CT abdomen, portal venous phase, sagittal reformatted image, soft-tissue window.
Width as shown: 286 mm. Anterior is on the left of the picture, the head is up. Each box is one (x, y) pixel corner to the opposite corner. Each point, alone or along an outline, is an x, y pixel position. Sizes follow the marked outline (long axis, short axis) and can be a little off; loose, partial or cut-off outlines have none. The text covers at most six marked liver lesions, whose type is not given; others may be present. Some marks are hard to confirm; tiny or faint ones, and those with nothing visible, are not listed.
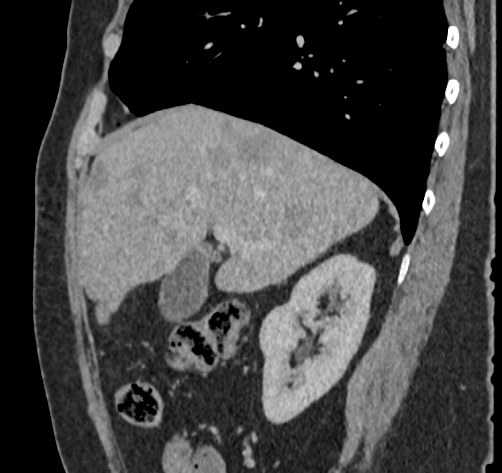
On this image: This plane shows at least seven marked areas, which belong to at least six liver lesions. (1) Hypoattenuating lesion mostly in the right hepatic lobe, at (249, 148). (2) Hypoattenuating focal lesion, in the right liver lobe, at (295, 219). (3) Hypoattenuating lesion, 1.5 x 1.4 cm, in the liver, outline 94,165 102,165 108,172 109,181 106,187 101,190 93,190 86,185 86,174. (4a) Hypoattenuating part, in the liver, at (134, 198). Only its margin lies in this plane. (5) Hypoattenuating lesion, in the liver, subcapsular, at (107, 304). This plane passes near its edge. (6) Hypoattenuating lesion in the right lobe, at (250, 270). This plane passes near its edge. Lesion 1 is hypoattenuating to the liver parenchyma by about 20 HU (65 versus 85 HU). It may consist of adjoining lesions.
Impression: Multiple liver lesions. All are hypoattenuating to the liver.